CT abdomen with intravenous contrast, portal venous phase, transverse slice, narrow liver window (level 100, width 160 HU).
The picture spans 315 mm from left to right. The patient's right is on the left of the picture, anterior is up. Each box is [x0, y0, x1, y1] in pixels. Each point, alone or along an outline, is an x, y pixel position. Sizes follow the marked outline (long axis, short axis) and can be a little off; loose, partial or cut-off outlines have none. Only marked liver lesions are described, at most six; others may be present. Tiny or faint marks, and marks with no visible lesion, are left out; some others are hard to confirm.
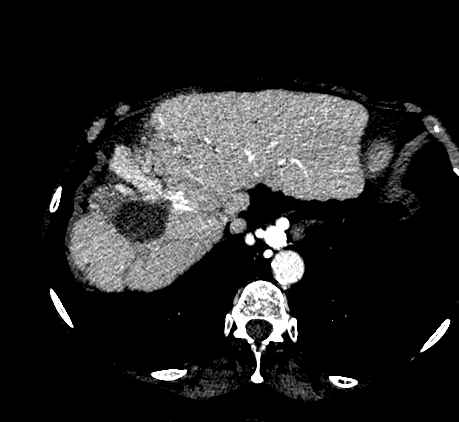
FINDINGS: There is a hypoattenuating mass lesion in the right hepatic lobe, measuring about 54 by 34 mm. It measures about 50 HU against about 115 HU in the liver around it. It enhances only in part, measuring from about 30 to 90 HU. Its bounding box is [93, 190, 169, 243].
Impression: Hypoattenuating mass lesion in the right hepatic lobe, up to 5.4 cm here.